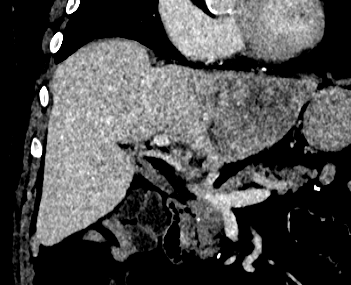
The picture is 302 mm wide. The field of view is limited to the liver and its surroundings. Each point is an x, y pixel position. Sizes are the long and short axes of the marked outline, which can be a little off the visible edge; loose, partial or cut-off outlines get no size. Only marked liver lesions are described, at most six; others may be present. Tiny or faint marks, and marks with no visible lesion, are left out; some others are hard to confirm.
CT abdomen, coronal reformat, narrow liver window (level 90, width 160 HU).
Description: There is a hypoattenuating lesion in the left liver lobe, measuring about 98 x 71 mm. It measures about 75 HU against about 100 HU in the liver around it.
Summary: Hypoattenuating lesion in the left liver lobe, 9.8 cm on this plane.